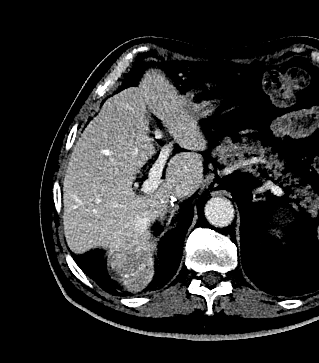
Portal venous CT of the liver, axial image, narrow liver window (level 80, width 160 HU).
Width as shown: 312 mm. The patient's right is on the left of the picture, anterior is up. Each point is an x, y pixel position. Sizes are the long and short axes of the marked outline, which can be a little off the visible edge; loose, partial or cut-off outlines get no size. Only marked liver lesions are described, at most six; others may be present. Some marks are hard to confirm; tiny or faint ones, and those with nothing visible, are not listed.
Findings: Large almost isoattenuating lesion in the right lobe, subcapsular. It measures about 90 HU against about 95 HU in the liver around it. It lies at (132, 267).
IMPRESSION: Large almost isoattenuating lesion in the right lobe on this slice.